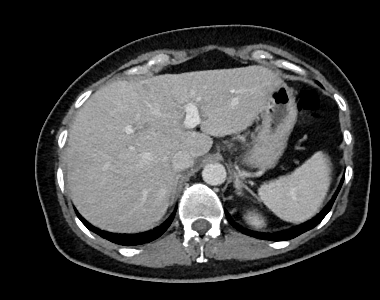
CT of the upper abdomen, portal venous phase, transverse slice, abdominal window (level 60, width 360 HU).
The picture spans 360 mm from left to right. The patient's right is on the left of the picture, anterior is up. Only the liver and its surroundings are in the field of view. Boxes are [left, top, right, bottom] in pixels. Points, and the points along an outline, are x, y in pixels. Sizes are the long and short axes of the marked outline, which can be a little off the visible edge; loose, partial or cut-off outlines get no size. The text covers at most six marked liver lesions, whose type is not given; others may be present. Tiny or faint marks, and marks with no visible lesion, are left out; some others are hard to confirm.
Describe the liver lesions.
There is a hypoattenuating lesion in the liver, measuring about 6 mm. It is too small to characterize.
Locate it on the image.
It lies within [144, 123, 149, 128].